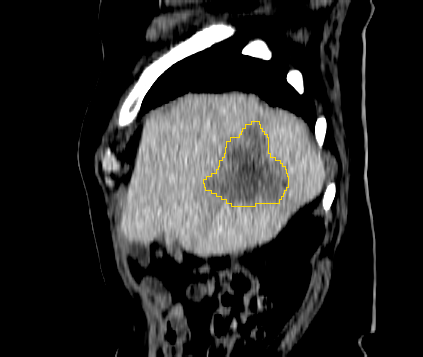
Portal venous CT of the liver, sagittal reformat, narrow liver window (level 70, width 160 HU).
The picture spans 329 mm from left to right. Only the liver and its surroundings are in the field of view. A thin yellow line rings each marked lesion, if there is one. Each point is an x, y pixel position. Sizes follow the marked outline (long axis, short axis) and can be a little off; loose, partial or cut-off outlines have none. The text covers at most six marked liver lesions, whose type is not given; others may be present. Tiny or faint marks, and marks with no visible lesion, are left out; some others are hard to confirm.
Findings: There is a poorly enhancing, hypoattenuating lesion in the right liver lobe, measuring about 6.8 x 6.0 cm. It measures about 55 HU against about 90 HU in the liver around it.
Impression: Poorly enhancing, hypoattenuating lesion, 6.8 cm, in the right liver lobe.